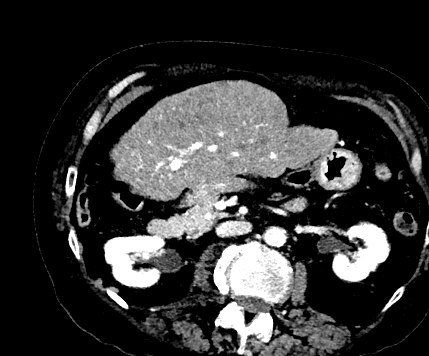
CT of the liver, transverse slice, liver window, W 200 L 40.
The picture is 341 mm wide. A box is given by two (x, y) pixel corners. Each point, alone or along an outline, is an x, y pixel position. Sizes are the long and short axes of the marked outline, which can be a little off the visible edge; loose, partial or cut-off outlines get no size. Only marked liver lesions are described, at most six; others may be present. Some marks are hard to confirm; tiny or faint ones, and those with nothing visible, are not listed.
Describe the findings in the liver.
There is a hypoattenuating lesion in the liver, measuring about 6 mm. It is too small to characterize.
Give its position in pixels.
Position: (178, 121)-(184, 127).